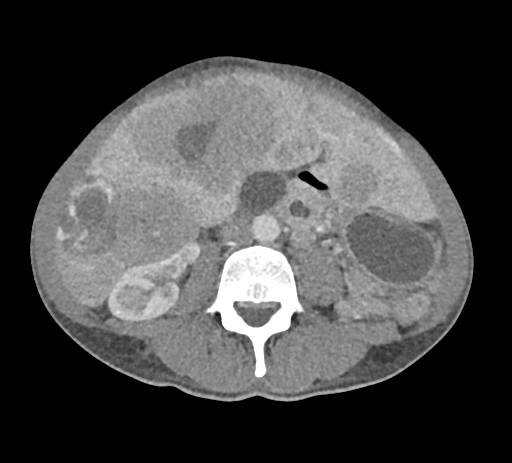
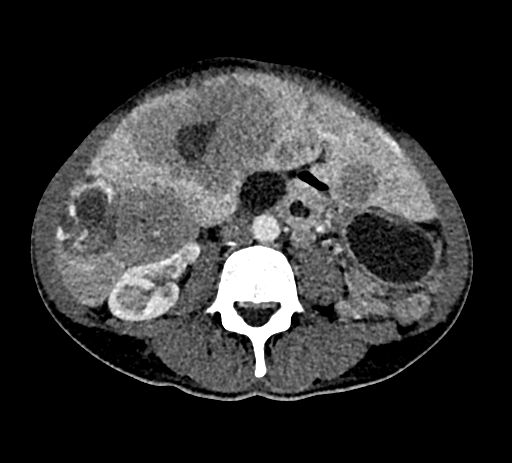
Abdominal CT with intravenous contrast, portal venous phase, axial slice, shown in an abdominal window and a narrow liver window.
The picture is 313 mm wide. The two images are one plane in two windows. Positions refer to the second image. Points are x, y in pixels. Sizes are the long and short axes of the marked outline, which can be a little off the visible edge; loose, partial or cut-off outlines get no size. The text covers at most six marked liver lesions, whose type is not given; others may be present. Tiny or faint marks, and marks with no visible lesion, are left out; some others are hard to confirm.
Description: This slice shows at least three marked liver lesions. (1) Hypoattenuating mass, 10.4 x 6.8 cm overall, in the liver, at (209, 136). (2) Oval hypoattenuating mass, 8.1 x 4.7 cm, in the right liver lobe, at (144, 227). (3) Hypoattenuating lesion mainly in the left lobe, at (364, 174). Lesion 1 is hypoattenuating to the liver parenchyma by about 30 HU (80 versus 110 HU). It enhances only in part, measuring from about 35 to 100 HU. It could be a cluster of lesions or two adjacent lesions that have merged.
IMPRESSION: Multiple liver lesions in both lobes, up to 10.4 cm here. All are hypoattenuating to the liver.